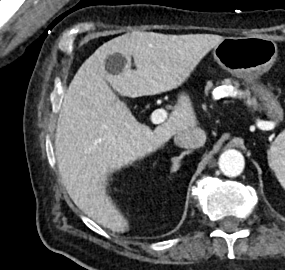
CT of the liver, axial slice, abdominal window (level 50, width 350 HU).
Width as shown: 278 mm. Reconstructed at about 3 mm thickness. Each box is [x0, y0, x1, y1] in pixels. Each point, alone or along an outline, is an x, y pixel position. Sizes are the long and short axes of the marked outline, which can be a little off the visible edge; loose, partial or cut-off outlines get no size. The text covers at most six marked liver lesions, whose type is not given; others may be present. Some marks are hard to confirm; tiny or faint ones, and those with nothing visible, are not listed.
Description: Rounded hypoattenuating lesion in the right liver lobe, toward the front, about 2.3 x 2.1 cm. It is hypoattenuating to the liver parenchyma by about 100 HU (5 versus 105 HU). It is well defined. It lies within [105, 53, 126, 74].
Summary: Rounded hypoattenuating lesion in the right liver lobe, 2.3 cm on this slice.